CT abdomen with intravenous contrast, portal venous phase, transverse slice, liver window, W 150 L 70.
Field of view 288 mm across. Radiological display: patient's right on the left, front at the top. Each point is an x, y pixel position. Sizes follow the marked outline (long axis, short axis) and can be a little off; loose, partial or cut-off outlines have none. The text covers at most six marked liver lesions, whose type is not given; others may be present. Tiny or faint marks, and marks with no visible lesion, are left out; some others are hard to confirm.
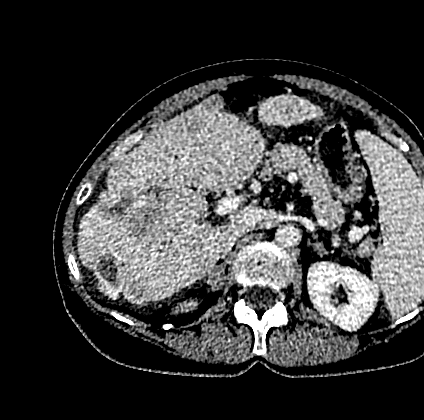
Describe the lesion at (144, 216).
Hypoattenuating mass in the right lobe. It measures about 75 HU against about 95 HU in the liver around it. It enhances unevenly, from about 45 to 105 HU.
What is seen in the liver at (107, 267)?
Ovoid hypoattenuating lesion in the right lobe, about 20 by 14 mm. It is hypoattenuating to the liver parenchyma by about 55 HU (40 versus 95 HU). Its margin is well defined.